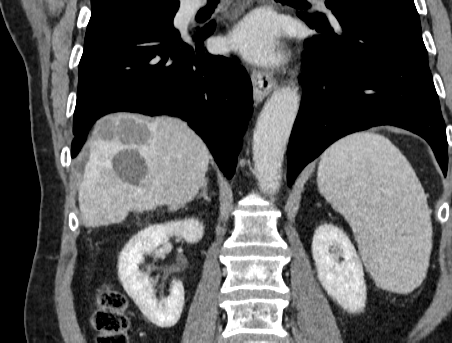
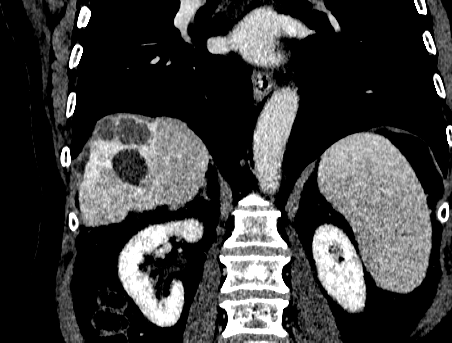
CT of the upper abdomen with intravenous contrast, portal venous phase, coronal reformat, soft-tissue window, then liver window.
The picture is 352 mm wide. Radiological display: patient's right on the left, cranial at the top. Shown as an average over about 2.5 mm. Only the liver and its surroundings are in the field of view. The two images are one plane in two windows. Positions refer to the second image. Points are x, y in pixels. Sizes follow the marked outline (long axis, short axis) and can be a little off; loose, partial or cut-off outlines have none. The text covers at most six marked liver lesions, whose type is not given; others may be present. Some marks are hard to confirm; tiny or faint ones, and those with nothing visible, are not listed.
Description: There is a hypoattenuating mass in the right lobe, abutting the liver capsule, measuring about 59 x 36 mm overall. It is hypoattenuating to the liver parenchyma by about 70 HU (45 versus 115 HU). It enhances only in part, measuring from about 15 to 80 HU. Its outline is notched, as when neighboring lesions touch. It is well defined.
Conclusion: Hypoattenuating mass, 5.9 cm, in the right lobe.